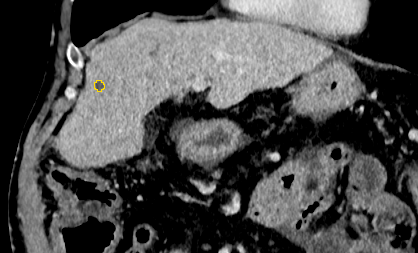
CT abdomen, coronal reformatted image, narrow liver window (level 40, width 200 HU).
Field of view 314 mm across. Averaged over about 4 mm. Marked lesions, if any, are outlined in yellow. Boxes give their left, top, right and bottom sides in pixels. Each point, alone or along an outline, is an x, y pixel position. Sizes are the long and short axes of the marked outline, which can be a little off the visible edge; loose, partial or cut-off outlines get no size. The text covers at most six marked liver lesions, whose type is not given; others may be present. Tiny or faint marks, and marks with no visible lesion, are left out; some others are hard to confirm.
Hypoattenuating focal lesion in the right liver lobe, about 0.8 cm. At this size it is too small to characterize.